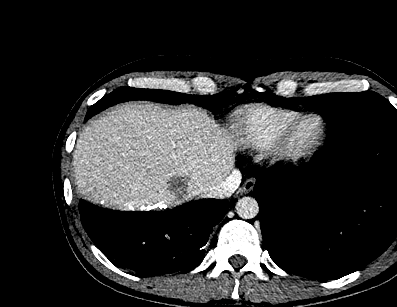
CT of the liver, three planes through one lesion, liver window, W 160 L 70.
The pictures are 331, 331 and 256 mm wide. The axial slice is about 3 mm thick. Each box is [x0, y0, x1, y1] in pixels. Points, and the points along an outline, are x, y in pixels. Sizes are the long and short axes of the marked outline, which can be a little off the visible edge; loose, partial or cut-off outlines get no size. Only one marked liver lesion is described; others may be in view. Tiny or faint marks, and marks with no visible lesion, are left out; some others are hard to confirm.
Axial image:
There is a round hypoattenuating lesion mostly in the right hepatic lobe, measuring about 20 by 18 mm. It is hypoattenuating to the liver parenchyma by about 45 HU (55 versus 100 HU). Location on the image: [167, 176, 187, 198].
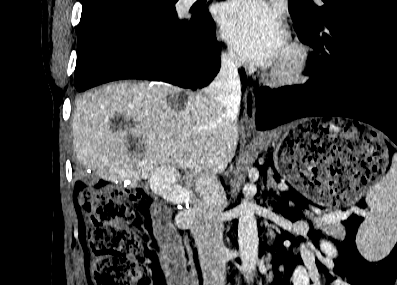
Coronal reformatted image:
19 by 18 mm. Position: [166, 91, 188, 111].
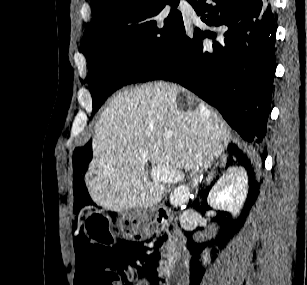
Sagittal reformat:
21 by 17 mm. Its bounding box is [176, 91, 198, 111].
Conclusion: The lesion is 1.9 x 2.0 x 1.7 cm in extent (transverse x anteroposterior x craniocaudal), about 3.2 mL.